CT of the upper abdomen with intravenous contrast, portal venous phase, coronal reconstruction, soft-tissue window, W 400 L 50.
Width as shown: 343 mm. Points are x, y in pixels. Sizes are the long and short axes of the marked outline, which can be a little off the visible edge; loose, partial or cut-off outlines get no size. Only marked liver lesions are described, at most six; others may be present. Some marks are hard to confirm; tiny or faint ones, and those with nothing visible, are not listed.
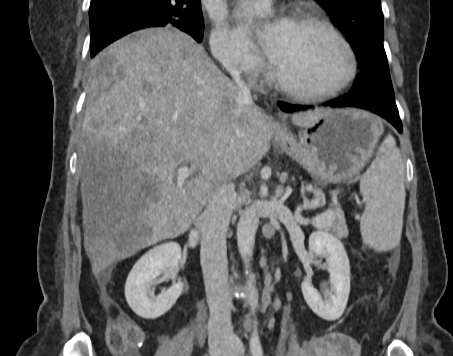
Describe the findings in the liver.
There are at least five marked areas on this plane; they are parts of at least four liver lesions. (1a) Hypoattenuating, poorly enhancing part in the right liver lobe, subcapsular, 107 x 64 mm overall, at (118, 191). (1b) 30 x 25 mm poorly enhancing, hypoattenuating part in the right liver lobe, at (106, 72). (2) 9 x 7 mm hypoattenuating focal lesion in the right lobe, at (147, 86). (3) Hypoattenuating lesion in the liver, at (242, 121). This plane passes near its edge. (4) Hypoattenuating lesion, in the liver, at (227, 104). This plane passes near its edge. Lesion 2 is too small to characterize.
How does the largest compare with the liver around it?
Part 1a is hypoattenuating to the liver parenchyma by about 35 HU (40 versus 75 HU). It may consist of adjoining lesions.